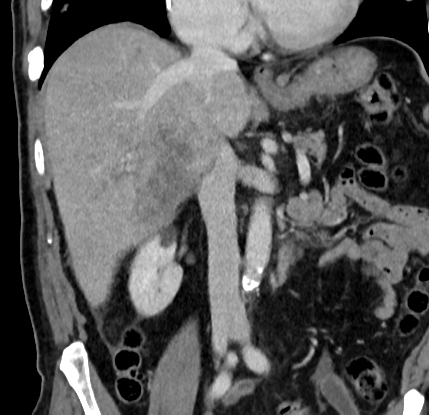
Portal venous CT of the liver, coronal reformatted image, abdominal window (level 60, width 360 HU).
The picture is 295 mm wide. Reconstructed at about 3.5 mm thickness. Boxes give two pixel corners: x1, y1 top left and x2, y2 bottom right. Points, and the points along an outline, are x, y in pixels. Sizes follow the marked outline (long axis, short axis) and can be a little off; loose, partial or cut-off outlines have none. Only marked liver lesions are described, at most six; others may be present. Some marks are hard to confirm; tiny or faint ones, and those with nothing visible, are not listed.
- Findings: A large hypoattenuating mass is seen mostly in the right hepatic lobe.
- Appearance: Its attenuation is about 60 HU; the adjacent liver is about 90 HU. It enhances only in part, measuring from about 35 to 90 HU.
- Position: It lies at (163, 173).
- Impression: Large hypoattenuating mass mostly in the right hepatic lobe.